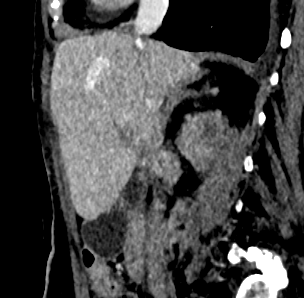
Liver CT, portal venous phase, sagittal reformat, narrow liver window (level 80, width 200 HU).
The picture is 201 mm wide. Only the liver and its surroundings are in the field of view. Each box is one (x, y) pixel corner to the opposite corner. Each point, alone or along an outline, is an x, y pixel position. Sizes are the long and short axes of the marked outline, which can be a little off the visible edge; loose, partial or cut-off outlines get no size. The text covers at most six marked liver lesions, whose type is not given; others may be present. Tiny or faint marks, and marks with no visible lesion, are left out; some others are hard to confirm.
Hypoattenuating lesion in the liver. It measures about 70 HU against about 95 HU in the liver around it. Location on the image: (127, 136).